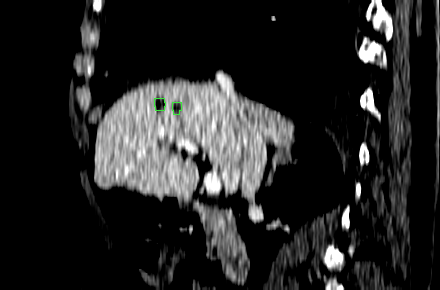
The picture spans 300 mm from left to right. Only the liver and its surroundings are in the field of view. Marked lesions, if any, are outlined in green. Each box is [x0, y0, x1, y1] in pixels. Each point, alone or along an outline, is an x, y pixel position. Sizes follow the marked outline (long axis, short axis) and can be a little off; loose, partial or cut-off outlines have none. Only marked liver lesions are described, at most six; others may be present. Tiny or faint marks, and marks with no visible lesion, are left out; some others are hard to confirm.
CT of the upper abdomen, sagittal reformatted image, liver window.
This plane shows two marked liver lesions. (1) 9 by 7 mm hypoattenuating lesion in the left hepatic lobe, at (159, 103). (2) 8 by 6 mm hypoattenuating lesion in the liver, at (176, 106). At this size, both are too small to characterize.